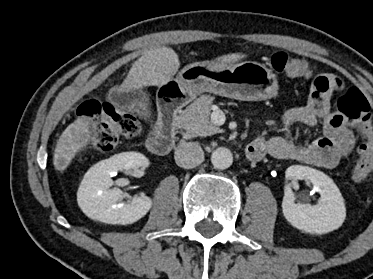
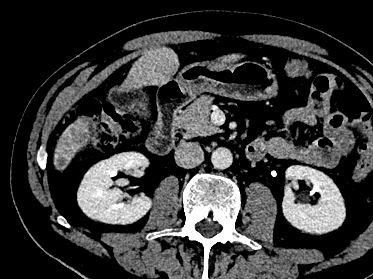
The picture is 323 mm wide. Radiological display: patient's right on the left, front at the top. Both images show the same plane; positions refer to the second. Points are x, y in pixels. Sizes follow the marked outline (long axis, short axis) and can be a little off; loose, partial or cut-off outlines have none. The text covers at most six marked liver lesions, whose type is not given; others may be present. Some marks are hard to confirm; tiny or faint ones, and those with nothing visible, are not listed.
CT of the upper abdomen, axial slice, shown in an abdominal window and a narrow liver window.
- Findings: A hypoattenuating lesion is seen in the right liver lobe. It is larger on the slices above.
- Position: (61, 162).
- Impression: Hypoattenuating lesion in the right liver lobe on this slice.